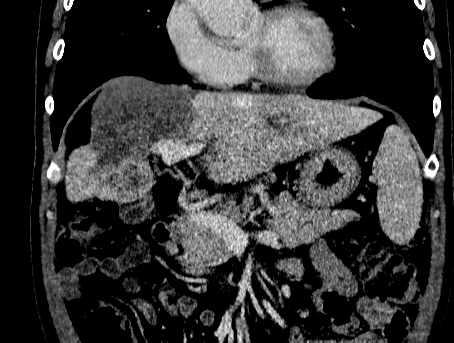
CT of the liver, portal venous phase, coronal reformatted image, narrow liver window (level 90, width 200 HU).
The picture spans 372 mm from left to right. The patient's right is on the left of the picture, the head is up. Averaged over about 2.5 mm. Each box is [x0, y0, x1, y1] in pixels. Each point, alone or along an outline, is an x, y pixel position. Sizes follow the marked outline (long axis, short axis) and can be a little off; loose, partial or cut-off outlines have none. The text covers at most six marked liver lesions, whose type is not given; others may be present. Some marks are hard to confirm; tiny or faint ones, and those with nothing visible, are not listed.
On this image: This plane shows two marked liver lesions. (1) Lobulated hypoattenuating, poorly enhancing lesion, 104 by 72 mm overall, mainly in the right lobe, abutting the liver capsule, within [91, 78, 193, 199]. (2) Hypoattenuating focal lesion in the left liver lobe, at (278, 122). Lesion 1's attenuation is about 50 HU; the adjacent liver is about 105 HU. It may consist of adjoining lesions.
Impression: Multiple liver lesions in both lobes, up to 10.4 cm here.